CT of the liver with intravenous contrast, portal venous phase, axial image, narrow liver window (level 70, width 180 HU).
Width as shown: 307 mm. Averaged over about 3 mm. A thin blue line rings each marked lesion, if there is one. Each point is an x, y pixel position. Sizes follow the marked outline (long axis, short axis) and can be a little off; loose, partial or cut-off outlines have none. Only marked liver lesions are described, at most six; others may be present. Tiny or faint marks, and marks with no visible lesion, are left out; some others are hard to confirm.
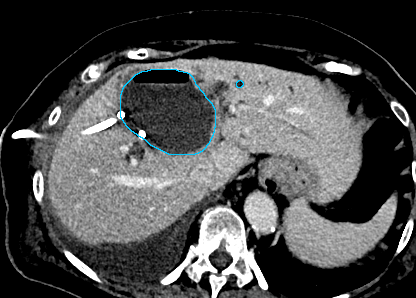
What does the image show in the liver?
This slice shows two marked liver lesions. (1) 74 by 58 mm hypoattenuating lesion in the liver, at (165, 107). (2) Hypoattenuating lesion, 4 mm, in the left hepatic lobe, at (239, 84). Lesion 2 is too small to characterize.
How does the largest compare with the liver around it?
Lesion 1's attenuation is about 15 HU; the adjacent liver is about 80 HU. It is heterogeneous. It is well circumscribed. A markedly hyperattenuating focus of over 1000 HU lies within it.